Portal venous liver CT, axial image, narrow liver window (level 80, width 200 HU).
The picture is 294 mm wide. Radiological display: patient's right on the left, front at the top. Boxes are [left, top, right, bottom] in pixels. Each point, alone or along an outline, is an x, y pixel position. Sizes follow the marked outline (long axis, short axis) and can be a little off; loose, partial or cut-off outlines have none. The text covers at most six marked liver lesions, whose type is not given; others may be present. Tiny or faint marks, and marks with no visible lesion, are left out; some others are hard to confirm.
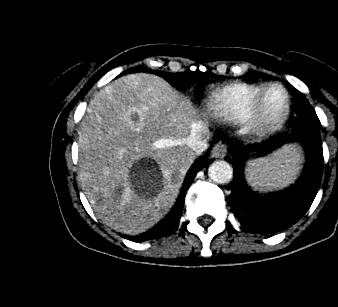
Findings: This slice shows at least four marked liver lesions. (1) Hypoattenuating, poorly enhancing mass mainly in the right lobe, 46 x 38 mm overall, within [128, 157, 180, 199]. (2) 12 x 8 mm hypoattenuating, poorly enhancing lesion in the right liver lobe, toward the back, within [113, 187, 123, 200]. (3) Hypoattenuating lesion, in the liver, at (135, 117). (4) Hypoattenuating lesion, 8 mm, in the right liver lobe, toward the back, within [96, 196, 103, 203]. Lesion 1 measures about 35 HU against about 90 HU in the liver around it. It could be a cluster of lesions or two adjacent lesions that have merged.
Summary: Multiple liver lesions, up to 4.6 cm here. All are hypoattenuating to the liver.